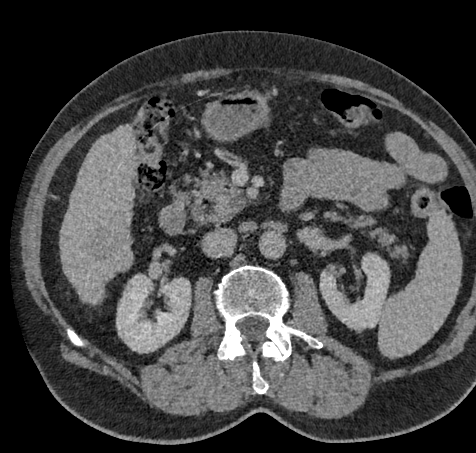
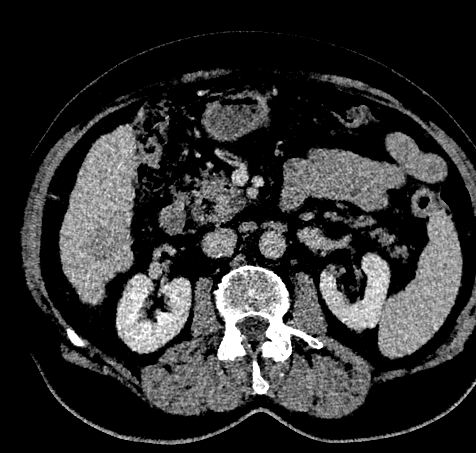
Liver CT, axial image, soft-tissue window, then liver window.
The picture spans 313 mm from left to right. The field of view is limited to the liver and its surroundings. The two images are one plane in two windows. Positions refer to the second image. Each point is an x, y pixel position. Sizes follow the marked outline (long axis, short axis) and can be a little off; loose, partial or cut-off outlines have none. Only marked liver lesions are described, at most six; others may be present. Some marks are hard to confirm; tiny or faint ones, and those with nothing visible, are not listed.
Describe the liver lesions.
Rounded faintly hypoattenuating lesion in the right lobe, about 24 by 22 mm.
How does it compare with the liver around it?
It measures about 65 HU against about 80 HU in the liver around it.